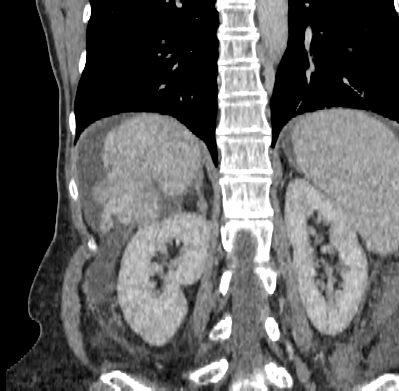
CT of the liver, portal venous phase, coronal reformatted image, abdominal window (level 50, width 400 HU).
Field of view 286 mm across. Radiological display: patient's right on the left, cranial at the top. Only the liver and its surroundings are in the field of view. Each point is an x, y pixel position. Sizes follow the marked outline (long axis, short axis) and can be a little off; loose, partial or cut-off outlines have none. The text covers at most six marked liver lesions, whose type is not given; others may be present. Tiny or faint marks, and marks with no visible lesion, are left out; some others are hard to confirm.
FINDINGS: A hypoattenuating lesion is seen in the right liver lobe. It measures about 60 HU against about 85 HU in the liver around it. It lies at (151, 185).
Conclusion: Hypoattenuating lesion in the right liver lobe.